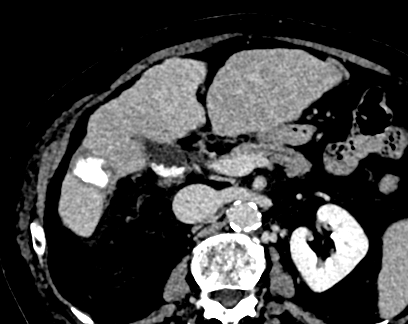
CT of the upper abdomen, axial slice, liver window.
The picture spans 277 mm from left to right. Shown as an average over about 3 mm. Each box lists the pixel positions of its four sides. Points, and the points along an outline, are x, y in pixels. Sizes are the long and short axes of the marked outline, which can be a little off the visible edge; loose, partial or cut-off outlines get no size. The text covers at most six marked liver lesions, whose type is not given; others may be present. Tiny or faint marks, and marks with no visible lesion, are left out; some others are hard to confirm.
On this image: Ovoid heterogeneous lesion in the right lobe, abutting the liver capsule, about 35 by 25 mm. It contains markedly hyperattenuating material (over 500 HU) at (97, 176). Its outline runs through (79, 150) (87, 150) (92, 154) (99, 155) (111, 165) (113, 169) (113, 185) (109, 191) (105, 193) (98, 193) (93, 189) (73, 180) (69, 176) (68, 166) (73, 160) (74, 154).
IMPRESSION: Ovoid heterogeneous lesion, 3.5 cm, in the right lobe.